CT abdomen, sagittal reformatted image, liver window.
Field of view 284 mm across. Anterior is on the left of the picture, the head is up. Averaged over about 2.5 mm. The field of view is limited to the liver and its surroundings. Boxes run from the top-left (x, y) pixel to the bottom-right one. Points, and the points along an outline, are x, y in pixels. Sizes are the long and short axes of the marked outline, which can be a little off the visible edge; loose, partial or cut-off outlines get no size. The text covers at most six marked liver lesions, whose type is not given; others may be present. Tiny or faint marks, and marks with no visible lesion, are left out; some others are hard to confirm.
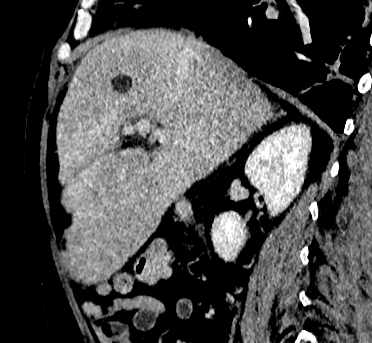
A round hypoattenuating lesion is seen in the left lobe; it measures about 16 x 14 mm on this plane. It measures about 0 HU against about 65 HU in the liver around it. It is well circumscribed. Outline: 117,75 125,75 129,77 131,85 128,91 115,91 112,85 112,79.